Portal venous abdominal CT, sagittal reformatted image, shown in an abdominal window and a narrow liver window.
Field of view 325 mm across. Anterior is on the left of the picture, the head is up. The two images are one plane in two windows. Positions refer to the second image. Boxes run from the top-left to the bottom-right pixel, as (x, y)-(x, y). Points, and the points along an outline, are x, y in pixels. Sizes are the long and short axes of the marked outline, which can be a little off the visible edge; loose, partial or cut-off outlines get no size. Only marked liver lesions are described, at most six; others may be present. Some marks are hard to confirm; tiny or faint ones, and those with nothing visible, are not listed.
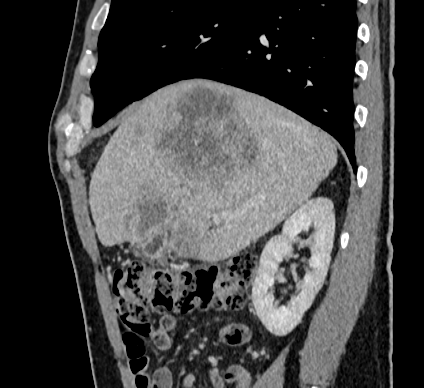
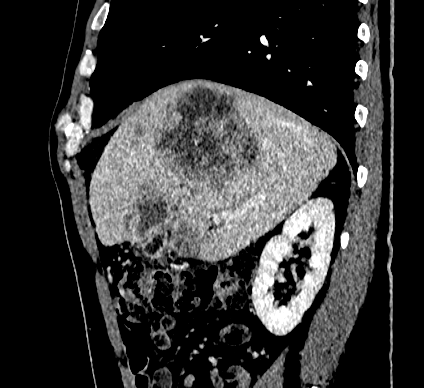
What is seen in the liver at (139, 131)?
Rounded hypoattenuating lesion in the liver, about 1.0 x 0.9 cm. It measures about 60 HU against about 85 HU in the liver around it.
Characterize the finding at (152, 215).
Large lobulated hypoattenuating mass lesion in the liver. Its attenuation is about 60 HU; the adjacent liver is about 90 HU. It enhances only in part, measuring from about 30 to 90 HU. It may consist of adjoining lesions.
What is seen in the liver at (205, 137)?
Hypoattenuating lesion mostly in the right hepatic lobe, about 8.1 x 7.2 cm. Its attenuation is about 45 HU; the adjacent liver is about 90 HU. It is partially enhancing, ranging from about 15 to 80 HU.